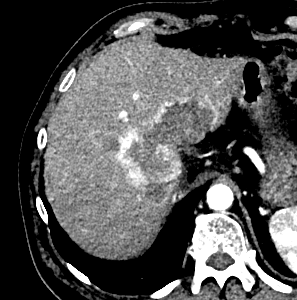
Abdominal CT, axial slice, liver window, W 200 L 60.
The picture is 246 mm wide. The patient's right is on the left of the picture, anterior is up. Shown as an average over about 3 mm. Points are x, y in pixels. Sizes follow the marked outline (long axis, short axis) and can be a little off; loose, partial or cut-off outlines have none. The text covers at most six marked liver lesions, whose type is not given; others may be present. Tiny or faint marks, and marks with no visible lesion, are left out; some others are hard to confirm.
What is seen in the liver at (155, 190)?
Round hypoattenuating lesion in the right liver lobe, about 1.9 x 1.8 cm. It measures about 50 HU against about 75 HU in the liver around it.
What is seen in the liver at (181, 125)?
Large lobulated hypoattenuating lesion in the liver. It measures about 55 HU against about 85 HU in the liver around it. It may consist of adjoining lesions.